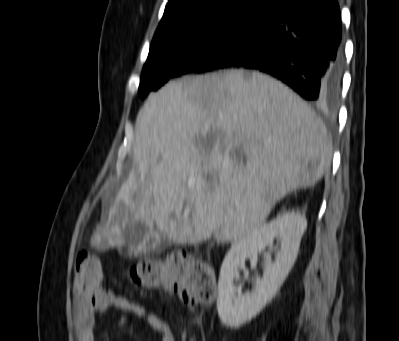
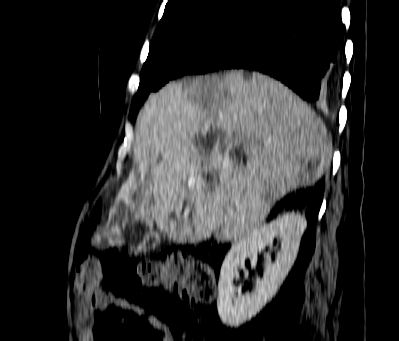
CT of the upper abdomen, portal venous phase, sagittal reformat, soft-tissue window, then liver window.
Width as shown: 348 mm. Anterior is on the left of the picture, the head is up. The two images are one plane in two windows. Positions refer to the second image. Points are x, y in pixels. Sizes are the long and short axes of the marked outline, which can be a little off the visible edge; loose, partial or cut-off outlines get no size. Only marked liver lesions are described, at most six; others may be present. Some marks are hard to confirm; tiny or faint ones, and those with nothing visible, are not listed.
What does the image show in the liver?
This plane shows seven marked areas, which belong to two liver lesions. (1a) Large lobulated hypoattenuating part, in the liver, at (133, 213). (1b) Poorly enhancing, hypoattenuating part, in the right hepatic lobe, at (213, 141). (1c) Hypoattenuating part, in the liver, at (185, 216). (1d) Hypoattenuating part, 12 by 10 mm, in the right hepatic lobe, toward the back, at (312, 165). (2) Hypoattenuating lesion, 10 by 8 mm, in the right lobe, at (247, 75). (1e) 7 by 4 mm hypoattenuating part in the liver, at (159, 157).
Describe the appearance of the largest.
Part 1a is hypoattenuating to the liver parenchyma by about 25 HU (55 versus 80 HU). It is partially enhancing, ranging from about 10 to 85 HU. It could be a cluster of lesions or two adjacent lesions that have merged.